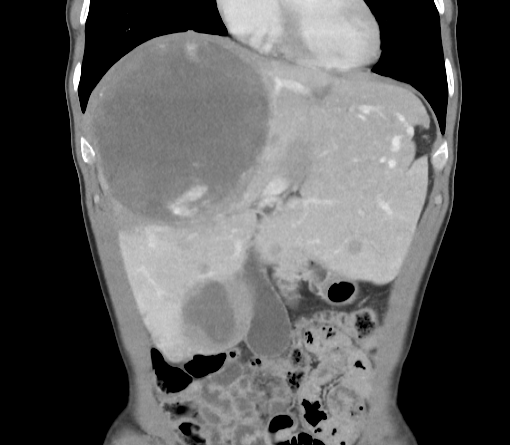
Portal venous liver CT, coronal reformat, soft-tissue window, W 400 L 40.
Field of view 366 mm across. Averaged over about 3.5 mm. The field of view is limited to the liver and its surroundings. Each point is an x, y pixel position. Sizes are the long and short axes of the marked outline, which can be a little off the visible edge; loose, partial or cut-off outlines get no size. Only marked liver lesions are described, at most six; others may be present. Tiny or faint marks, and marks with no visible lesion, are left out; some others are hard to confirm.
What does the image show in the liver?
There are at least eight marked areas on this plane; they are parts of at least seven liver lesions. (1a) Large hypoattenuating part, in the liver, subcapsular, at (183, 122). (2) Hypoattenuating, poorly enhancing mass, in the liver, at (207, 320). (3) 29 x 20 mm ovoid hypoattenuating focal lesion mostly in the left hepatic lobe, at (296, 166). (4) 16 x 9 mm oval hypoattenuating lesion in the left liver lobe, at (321, 92). (5) Round hypoattenuating focal lesion, 10 x 10 mm, in the left hepatic lobe, at (354, 246). (6) Hypoattenuating lesion, 7 mm, in the liver, at (203, 267). Lesion 6 is too small to characterize.
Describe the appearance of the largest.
Part 1a's attenuation is about 40 HU; the adjacent liver is about 110 HU. It enhances only in part, measuring from about 25 to 85 HU.